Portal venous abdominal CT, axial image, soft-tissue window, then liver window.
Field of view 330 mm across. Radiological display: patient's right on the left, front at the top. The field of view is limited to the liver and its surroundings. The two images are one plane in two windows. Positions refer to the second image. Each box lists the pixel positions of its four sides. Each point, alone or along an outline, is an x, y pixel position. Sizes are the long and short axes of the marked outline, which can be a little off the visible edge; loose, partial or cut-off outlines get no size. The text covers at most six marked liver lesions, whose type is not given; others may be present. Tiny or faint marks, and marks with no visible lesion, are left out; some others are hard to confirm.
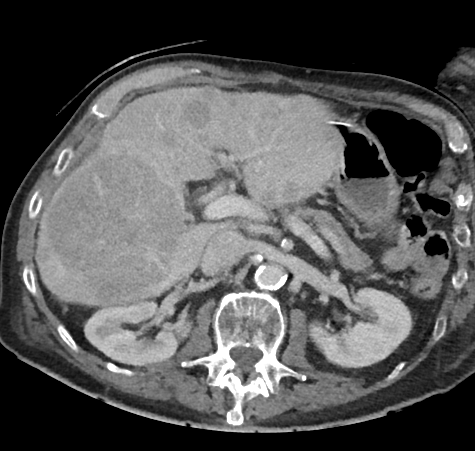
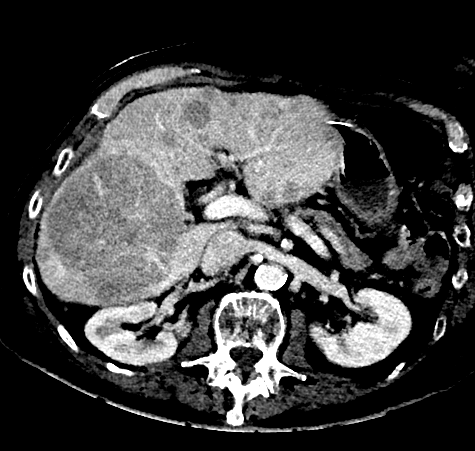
{"findings": "There are four marked areas on this slice; they are parts of three liver lesions. (1) 105 by 95 mm hypoattenuating mass lesion mainly in the right lobe, within left=45, top=154, right=182, bottom=303. (2a) Hypoattenuating part, 21 by 21 mm, in the left liver lobe, within left=182, top=100, right=209, bottom=128. (2b) Round hypoattenuating part, 12 by 10 mm, in the liver, within left=161, top=132, right=176, bottom=146. (3) 10 by 9 mm rounded hypoattenuating lesion in the left liver lobe, within left=285, top=183, right=297, bottom=195.", "appearance": "Lesion 1's attenuation is about 85 HU; the adjacent liver is about 110 HU.", "impression": "Multiple liver lesions in both lobes, up to 10.5 cm here. All are hypoattenuating to the liver."}